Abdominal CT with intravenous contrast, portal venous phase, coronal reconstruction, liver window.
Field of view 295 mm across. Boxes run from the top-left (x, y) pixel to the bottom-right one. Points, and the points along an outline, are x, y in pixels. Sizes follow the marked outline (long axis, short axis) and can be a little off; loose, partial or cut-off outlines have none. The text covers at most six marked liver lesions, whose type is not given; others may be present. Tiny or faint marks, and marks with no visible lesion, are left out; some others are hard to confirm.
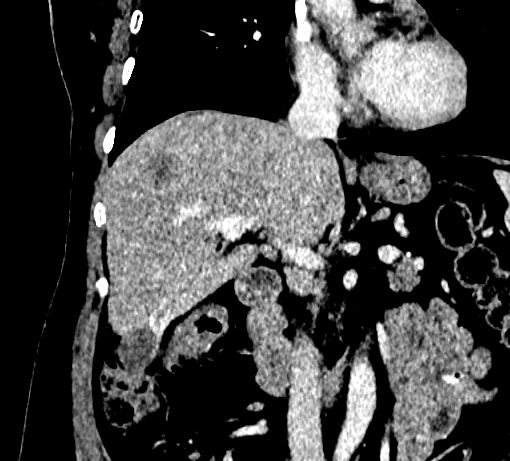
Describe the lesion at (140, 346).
Rounded hypoattenuating, poorly enhancing lesion in the right hepatic lobe, about 2.4 x 2.1 cm. Its attenuation is about 40 HU; the adjacent liver is about 70 HU.
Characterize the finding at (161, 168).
Round hypoattenuating focal lesion in the right liver lobe, about 2.1 x 2.0 cm. Its attenuation is about 50 HU; the adjacent liver is about 75 HU.